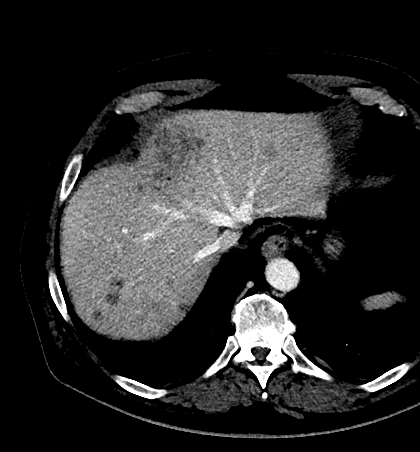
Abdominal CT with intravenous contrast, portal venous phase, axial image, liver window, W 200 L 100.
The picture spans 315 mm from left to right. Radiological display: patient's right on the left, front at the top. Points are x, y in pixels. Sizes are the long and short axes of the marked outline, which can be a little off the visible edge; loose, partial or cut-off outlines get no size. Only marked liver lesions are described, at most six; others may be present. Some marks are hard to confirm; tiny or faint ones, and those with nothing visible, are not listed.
On this image: At least four marked liver lesions are seen on this slice. (1) Hypoattenuating mass lesion, 52 by 40 mm, in the liver, at (173, 147). (2) 20 by 10 mm hypoattenuating lesion in the right hepatic lobe, toward the back, at (112, 297). (3) 8 mm hypoattenuating lesion in the right liver lobe, toward the back, at (97, 314). (4) Hypoattenuating focal lesion, in the right lobe, posteriorly, abutting the liver capsule, at (182, 307). This slice passes near its upper end. At this size, lesion 3 is too small to characterize. Lesion 1's attenuation is about 80 HU; the adjacent liver is about 105 HU.
Summary: Multiple liver lesions, up to 5.2 cm here. All are hypoattenuating to the liver.